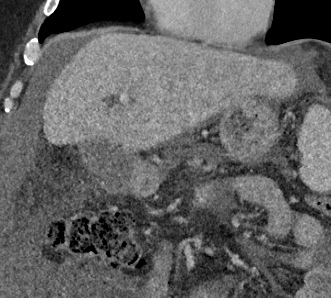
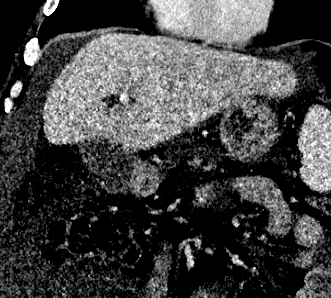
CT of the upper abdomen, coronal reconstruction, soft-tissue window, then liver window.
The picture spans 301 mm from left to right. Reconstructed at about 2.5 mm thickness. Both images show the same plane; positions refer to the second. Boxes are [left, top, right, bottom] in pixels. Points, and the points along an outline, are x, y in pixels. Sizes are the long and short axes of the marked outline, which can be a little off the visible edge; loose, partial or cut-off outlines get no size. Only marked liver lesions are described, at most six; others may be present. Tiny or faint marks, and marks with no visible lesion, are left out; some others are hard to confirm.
Findings: No liver lesion is outlined on this plane.